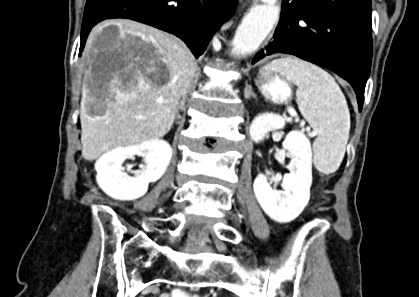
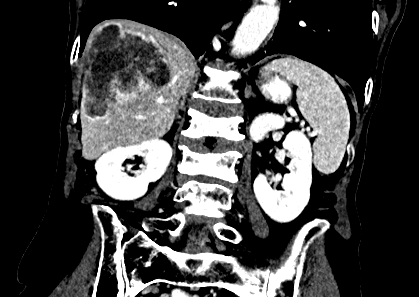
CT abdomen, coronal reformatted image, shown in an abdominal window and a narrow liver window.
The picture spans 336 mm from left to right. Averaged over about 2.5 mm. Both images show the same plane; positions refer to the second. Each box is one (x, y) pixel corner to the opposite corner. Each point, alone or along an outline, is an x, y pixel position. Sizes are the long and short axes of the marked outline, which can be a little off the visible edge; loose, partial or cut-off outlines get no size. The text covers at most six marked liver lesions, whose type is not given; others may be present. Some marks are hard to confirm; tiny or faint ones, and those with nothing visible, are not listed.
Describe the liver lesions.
A hypoattenuating lesion is seen in the right hepatic lobe; it measures about 7.7 x 6.9 cm on this plane.
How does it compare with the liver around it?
Its attenuation is about 55 HU; the adjacent liver is about 125 HU. Its attenuation is heterogeneous, from about 25 to 115 HU. It is well circumscribed.
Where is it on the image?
Location on the image: (84, 24) to (170, 116).